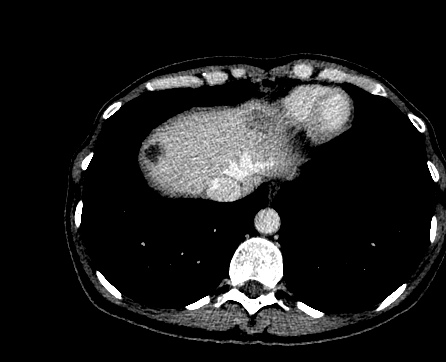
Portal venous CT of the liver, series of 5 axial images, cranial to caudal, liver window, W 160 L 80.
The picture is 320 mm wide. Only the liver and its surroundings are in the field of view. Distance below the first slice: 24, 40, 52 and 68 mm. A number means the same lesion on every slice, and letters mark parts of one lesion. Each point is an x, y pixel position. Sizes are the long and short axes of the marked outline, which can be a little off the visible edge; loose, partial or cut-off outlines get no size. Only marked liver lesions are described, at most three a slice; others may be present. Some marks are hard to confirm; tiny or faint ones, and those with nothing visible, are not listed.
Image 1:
This slice shows two marked liver lesions. (1) Hypoattenuating lesion in the left hepatic lobe, at (266, 120). (2) Hypoattenuating focal lesion, in the right liver lobe, at (154, 152). It is larger on the slices below. Lesion 1 is hypoattenuating to the liver parenchyma by about 20 HU (75 versus 95 HU).
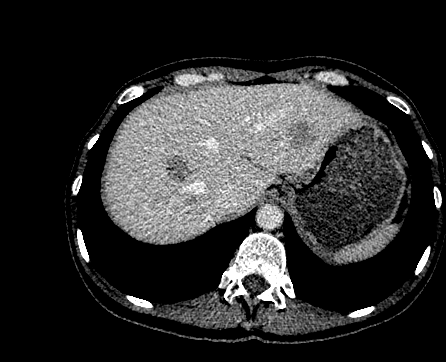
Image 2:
This slice shows three marked liver lesions. (3) 2.0 x 2.0 cm round hypoattenuating lesion in the left liver lobe, at (301, 134). (2) Hypoattenuating lesion, 2.0 x 1.6 cm, in the liver, at (178, 169). (4) Hypoattenuating lesion in the liver, at (193, 199). This slice passes near its lower end. Lesion 3 is hypoattenuating to the liver parenchyma by about 25 HU (75 versus 100 HU).
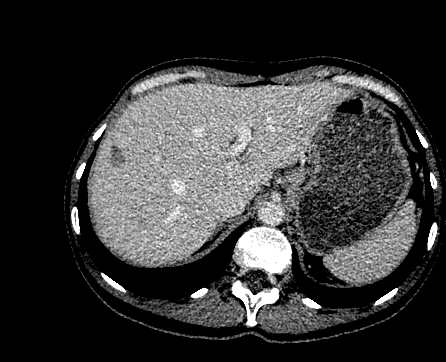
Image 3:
(5) There is an oval hypoattenuating lesion in the right lobe, measuring about 1.4 x 1.0 cm. It is hypoattenuating to the liver parenchyma by about 30 HU (70 versus 100 HU). Position: (116, 156).
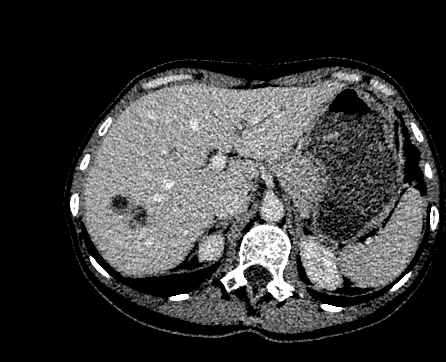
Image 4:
(6) This slice shows a hypoattenuating lesion in the right lobe, about 3.2 x 1.7 cm. It measures about 50 HU against about 100 HU in the liver around it. It enhances only in part, measuring from about 15 to 80 HU.
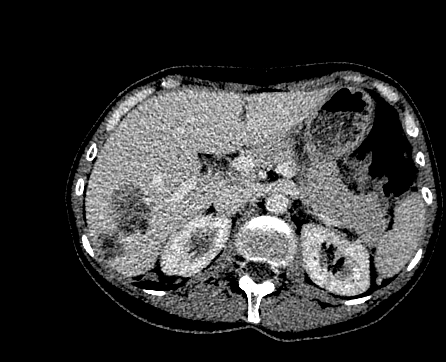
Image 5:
(6) A lobulated hypoattenuating, poorly enhancing mass lesion is seen in the right lobe; it measures about 5.7 x 3.2 cm overall on this slice. It measures about 60 HU against about 100 HU in the liver around it. It could be a cluster of lesions or two adjacent lesions that have merged.
Summary: Six marked liver lesions are seen on these slices in both lobes. The largest spans 42 mm transverse, 54 mm anteroposterior and 42 mm craniocaudal, volume about 27 mL.